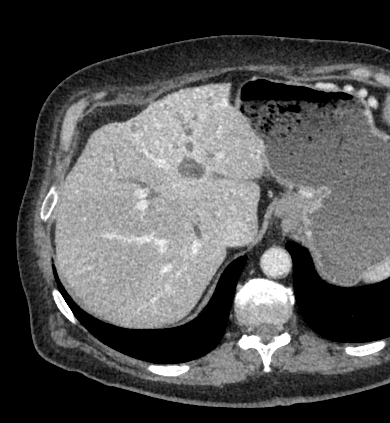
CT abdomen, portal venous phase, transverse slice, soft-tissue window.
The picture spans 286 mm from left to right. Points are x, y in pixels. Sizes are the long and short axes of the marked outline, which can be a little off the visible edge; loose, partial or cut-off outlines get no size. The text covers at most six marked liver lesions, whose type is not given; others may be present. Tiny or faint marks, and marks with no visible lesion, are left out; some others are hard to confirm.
{"findings": "Ovoid hypoattenuating lesion in the liver, about 20 by 14 mm.", "appearance": "Its attenuation is about 35 HU; the adjacent liver is about 125 HU. It is well circumscribed.", "impression": "Ovoid hypoattenuating lesion, 2.0 cm, in the liver."}